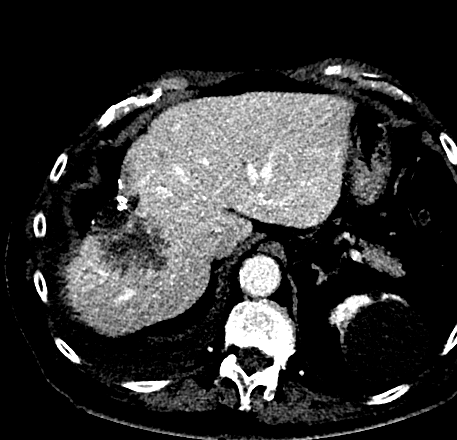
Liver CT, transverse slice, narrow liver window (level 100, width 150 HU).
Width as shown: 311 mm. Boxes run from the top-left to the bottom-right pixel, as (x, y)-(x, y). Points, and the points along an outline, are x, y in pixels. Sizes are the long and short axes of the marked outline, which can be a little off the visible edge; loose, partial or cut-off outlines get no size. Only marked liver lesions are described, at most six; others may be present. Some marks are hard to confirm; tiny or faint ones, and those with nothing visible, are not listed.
FINDINGS: There is a hypoattenuating mass lesion in the right liver lobe. It is hypoattenuating to the liver parenchyma by about 50 HU (70 versus 120 HU). It is heterogeneous, ranging from about 30 to 105 HU. Location on the image: (128, 244).
Summary: Hypoattenuating mass lesion in the right liver lobe.